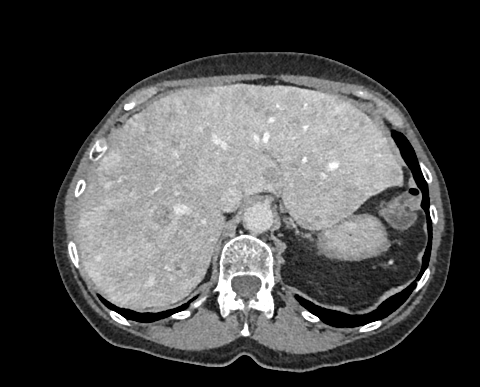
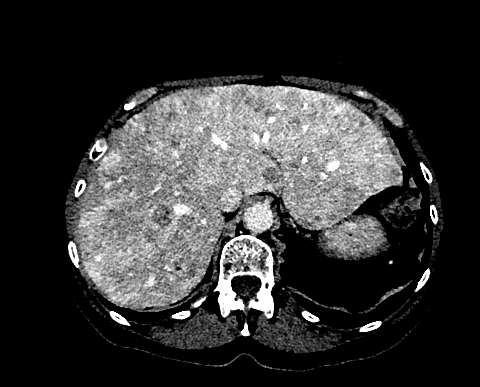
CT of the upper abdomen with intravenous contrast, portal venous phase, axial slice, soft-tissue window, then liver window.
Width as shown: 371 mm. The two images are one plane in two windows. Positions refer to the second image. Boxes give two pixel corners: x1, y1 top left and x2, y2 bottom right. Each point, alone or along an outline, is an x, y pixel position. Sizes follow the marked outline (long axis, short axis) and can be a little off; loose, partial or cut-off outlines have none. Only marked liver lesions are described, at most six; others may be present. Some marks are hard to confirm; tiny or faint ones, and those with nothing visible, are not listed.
Findings: This slice shows at least ten marked liver lesions. (1) Faintly hypoattenuating lesion in the left lobe, at (240, 94). (2) Round hypoattenuating focal lesion, 19 x 16 mm, in the right hepatic lobe, outline 160,205 167,206 172,213 172,220 170,224 163,228 158,227 153,221 152,217 154,210. (3) 15 x 13 mm rounded hypoattenuating lesion in the left lobe, outline 268,167 274,167 279,170 281,177 277,182 268,183 264,179 262,174. (4) Hypoattenuating lesion in the right lobe, posteriorly, at (188, 270). This slice passes near its upper end. (5) Slightly hypoattenuating focal lesion, 13 x 11 mm, in the left lobe, outline 327,137 332,137 336,140 337,146 335,148 325,150 321,146 322,140. (6) Hypoattenuating lesion, in the left hepatic lobe, at (350, 189). Lesion 1 is hypoattenuating to the liver parenchyma by about 15 HU (115 versus 130 HU).
Summary: Multiple liver lesions in both lobes. All are hypoattenuating to the liver.